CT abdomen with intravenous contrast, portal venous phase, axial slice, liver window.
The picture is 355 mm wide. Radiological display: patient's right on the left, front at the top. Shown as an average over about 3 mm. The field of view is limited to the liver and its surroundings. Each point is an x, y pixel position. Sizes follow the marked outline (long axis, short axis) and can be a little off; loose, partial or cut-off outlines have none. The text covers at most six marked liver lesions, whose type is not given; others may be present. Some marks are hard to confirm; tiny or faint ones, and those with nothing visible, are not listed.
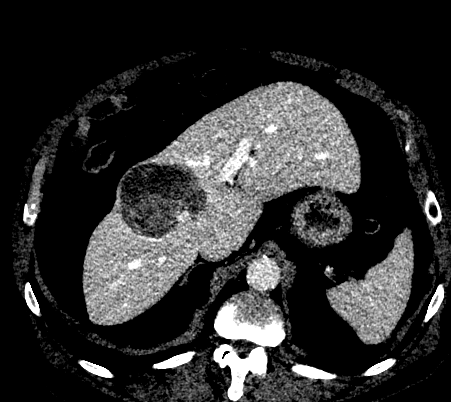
A rounded hypoattenuating mass lesion is seen in the liver; it measures about 69 x 58 mm on this slice. It is hypoattenuating to the liver parenchyma by about 75 HU (60 versus 135 HU). It enhances only in part, measuring from about 30 to 95 HU. Its margin is well defined.